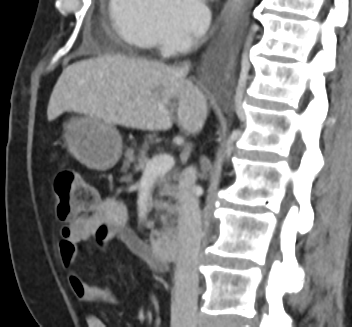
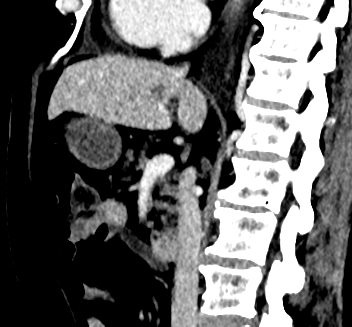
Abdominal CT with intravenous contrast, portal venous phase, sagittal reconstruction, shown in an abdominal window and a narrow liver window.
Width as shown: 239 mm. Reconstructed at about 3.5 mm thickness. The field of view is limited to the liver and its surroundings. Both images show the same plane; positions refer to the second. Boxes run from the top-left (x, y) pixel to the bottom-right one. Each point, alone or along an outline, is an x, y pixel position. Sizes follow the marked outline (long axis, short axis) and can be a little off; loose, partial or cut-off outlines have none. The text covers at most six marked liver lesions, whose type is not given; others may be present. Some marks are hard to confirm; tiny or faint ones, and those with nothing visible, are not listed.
There is a hypoattenuating lesion in the left hepatic lobe, measuring about 0.9 cm. At this size it is too small to characterize. Outline: 155,85 162,85 163,90 161,96 158,96 156,93 152,92 152,88.